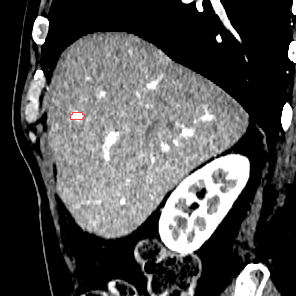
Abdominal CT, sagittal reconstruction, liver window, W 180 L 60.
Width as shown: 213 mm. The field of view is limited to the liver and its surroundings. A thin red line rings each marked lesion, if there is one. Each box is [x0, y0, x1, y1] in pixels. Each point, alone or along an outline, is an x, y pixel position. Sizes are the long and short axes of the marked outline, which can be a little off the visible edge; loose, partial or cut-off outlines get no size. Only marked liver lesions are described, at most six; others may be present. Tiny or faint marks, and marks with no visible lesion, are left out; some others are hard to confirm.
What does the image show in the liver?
A hyperattenuating lesion is seen in the liver; it measures about 9 x 5 mm on this plane. At this size it is too small to characterize.